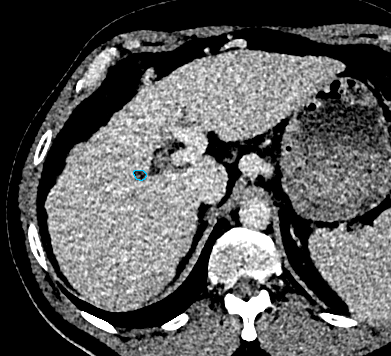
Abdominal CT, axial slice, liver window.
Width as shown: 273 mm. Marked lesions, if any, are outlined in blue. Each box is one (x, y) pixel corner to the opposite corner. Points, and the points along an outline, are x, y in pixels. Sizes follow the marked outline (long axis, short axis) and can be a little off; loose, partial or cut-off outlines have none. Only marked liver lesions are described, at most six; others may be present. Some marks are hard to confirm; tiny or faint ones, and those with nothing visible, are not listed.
{"findings": "A hypoattenuating lesion is seen in the right liver lobe; it measures about 8 by 6 mm on this slice. At this size it is too small to characterize.", "impression": "Hypoattenuating lesion in the right liver lobe, up to 8 mm here."}